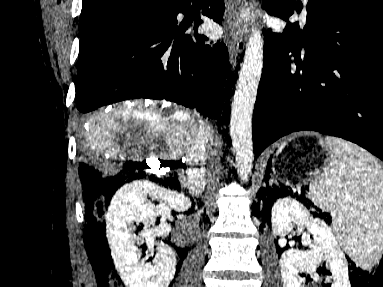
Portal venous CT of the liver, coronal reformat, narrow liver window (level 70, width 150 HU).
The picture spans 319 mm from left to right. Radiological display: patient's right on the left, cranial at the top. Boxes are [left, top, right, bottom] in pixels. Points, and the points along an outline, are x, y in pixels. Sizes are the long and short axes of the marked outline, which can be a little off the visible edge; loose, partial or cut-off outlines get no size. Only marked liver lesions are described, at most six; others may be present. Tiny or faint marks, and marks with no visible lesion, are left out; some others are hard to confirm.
On this image: This plane shows two marked liver lesions. (1) 50 x 33 mm ovoid poorly enhancing, hypoattenuating mass lesion in the right liver lobe, within [114, 116, 167, 158]. (2) Rounded hypoattenuating, poorly enhancing lesion in the right hepatic lobe, at (167, 111). This plane passes near its edge. Lesion 1 is hypoattenuating to the liver parenchyma by about 40 HU (60 versus 100 HU).
Impression: Multiple liver lesions in the right lobe, up to 5.0 cm here.